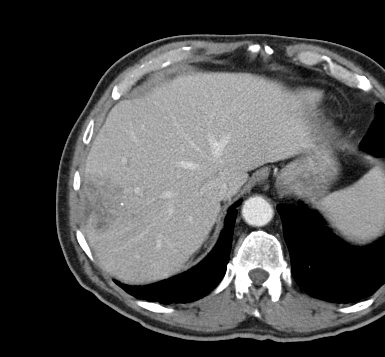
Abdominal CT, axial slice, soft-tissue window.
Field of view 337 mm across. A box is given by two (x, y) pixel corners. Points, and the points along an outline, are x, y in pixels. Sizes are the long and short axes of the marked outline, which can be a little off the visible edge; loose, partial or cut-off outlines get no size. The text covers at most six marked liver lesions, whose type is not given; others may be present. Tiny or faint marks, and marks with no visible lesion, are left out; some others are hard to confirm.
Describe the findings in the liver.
This slice shows an oval hypoattenuating mass in the right hepatic lobe. This slice passes near its upper end.
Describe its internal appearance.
It measures about 65 HU against about 105 HU in the liver around it.
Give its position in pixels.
Position: (102, 202).